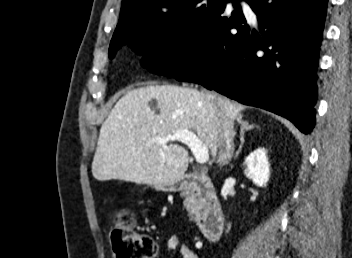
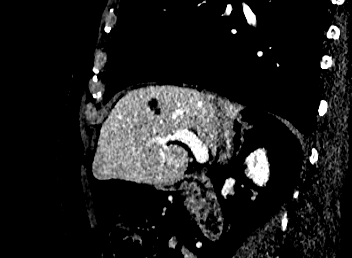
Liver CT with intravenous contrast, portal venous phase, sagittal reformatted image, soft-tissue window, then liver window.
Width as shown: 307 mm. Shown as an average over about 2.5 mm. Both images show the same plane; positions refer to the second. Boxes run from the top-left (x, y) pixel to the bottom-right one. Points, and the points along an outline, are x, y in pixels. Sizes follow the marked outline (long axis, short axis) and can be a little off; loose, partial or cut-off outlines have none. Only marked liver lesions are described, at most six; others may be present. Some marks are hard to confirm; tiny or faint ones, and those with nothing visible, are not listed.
There is a hypoattenuating lesion in the liver, measuring about 15 by 8 mm. It measures about 15 HU against about 140 HU in the liver around it. It is well circumscribed. Location on the image: (148, 99) to (159, 114).